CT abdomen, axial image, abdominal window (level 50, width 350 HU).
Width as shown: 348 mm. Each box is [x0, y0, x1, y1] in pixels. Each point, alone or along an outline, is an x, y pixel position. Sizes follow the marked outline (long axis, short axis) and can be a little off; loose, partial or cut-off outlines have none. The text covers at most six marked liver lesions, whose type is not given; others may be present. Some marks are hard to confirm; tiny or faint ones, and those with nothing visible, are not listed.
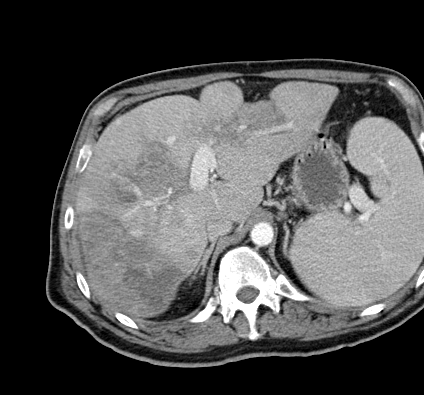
Findings: This slice shows three marked areas that join into one lesion outside it. (1a) Large lobulated hypoattenuating part in the right hepatic lobe, at (147, 279). (1b) Lobulated hypoattenuating part mainly in the right lobe, 6.4 x 4.7 cm overall, outline 144,140 159,141 167,147 170,155 182,171 182,180 178,186 169,188 164,193 153,196 140,193 135,203 131,205 122,205 110,196 108,191 109,182 118,175 119,171 131,168 135,164 142,152. (1c) Hypoattenuating part, 6.4 x 2.9 cm, in the left liver lobe, outline 266,100 271,100 275,103 285,116 285,122 264,131 252,133 249,138 241,145 234,145 228,142 220,141 210,135 210,131 220,121 229,118 237,111 241,105 254,104. Part 1a measures about 55 HU against about 85 HU in the liver around it. Its outline is notched, as when neighboring lesions touch.